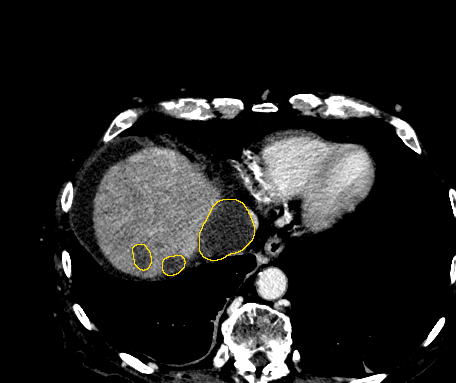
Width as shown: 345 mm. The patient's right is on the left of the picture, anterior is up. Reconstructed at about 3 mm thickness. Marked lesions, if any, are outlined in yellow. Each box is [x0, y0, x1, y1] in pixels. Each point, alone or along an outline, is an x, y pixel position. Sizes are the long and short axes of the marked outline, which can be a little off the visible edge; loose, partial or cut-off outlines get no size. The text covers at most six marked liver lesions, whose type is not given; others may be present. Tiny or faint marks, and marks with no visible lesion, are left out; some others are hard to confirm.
CT of the liver, portal venous phase, axial image, liver window.
One marked liver lesion appears as three separate parts on this slice. (1a) 49 x 37 mm oval poorly enhancing, hypoattenuating part in the liver, abutting the liver capsule, at (229, 228). (1b) Oval hypoattenuating part, 19 x 13 mm, in the right liver lobe, toward the back, at (142, 257). (1c) Hypoattenuating, poorly enhancing part, 17 x 14 mm, in the right liver lobe, toward the back, subcapsular, at (172, 265). Part 1a measures about 45 HU against about 105 HU in the liver around it.